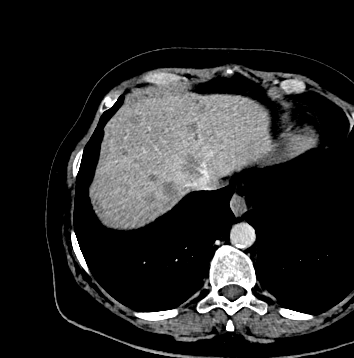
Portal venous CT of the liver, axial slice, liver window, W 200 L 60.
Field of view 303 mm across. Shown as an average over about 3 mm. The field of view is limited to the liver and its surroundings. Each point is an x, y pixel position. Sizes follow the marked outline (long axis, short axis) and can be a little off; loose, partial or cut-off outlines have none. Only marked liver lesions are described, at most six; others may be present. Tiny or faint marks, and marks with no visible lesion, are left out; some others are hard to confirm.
Findings: At least four marked liver lesions are seen on this slice. (1) Round hypoattenuating lesion, 18 by 16 mm, in the liver, at (192, 165). (2) 14 by 12 mm poorly enhancing, hypoattenuating focal lesion in the liver, at (169, 188). (3) 7 mm hypoattenuating lesion in the left liver lobe, at (192, 126). (4) Hypoattenuating focal lesion, 6 mm, in the liver, at (153, 178). Lesion 3 is too small to characterize. Lesion 1 measures about 65 HU against about 95 HU in the liver around it.
Impression: Multiple liver lesions, up to 1.8 cm here. All are hypoattenuating to the liver.